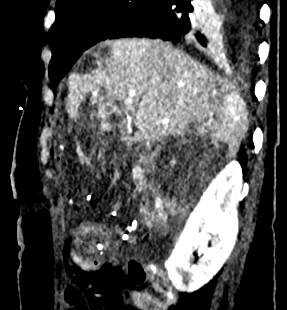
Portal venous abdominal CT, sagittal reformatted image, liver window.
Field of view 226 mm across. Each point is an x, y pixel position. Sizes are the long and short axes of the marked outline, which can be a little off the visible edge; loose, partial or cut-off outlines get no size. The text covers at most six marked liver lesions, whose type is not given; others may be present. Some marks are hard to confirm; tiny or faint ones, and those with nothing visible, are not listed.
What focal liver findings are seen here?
There are six marked areas on this plane; they are parts of four liver lesions. (1a) Large hypoattenuating part in the right lobe, at (181, 169). (1b) Large lobulated hypoattenuating part, mostly in the right hepatic lobe, at (89, 167). (2) 31 by 14 mm hypoattenuating mass in the right lobe, toward the front, abutting the liver capsule, at (89, 63). (1c) Hypoattenuating, poorly enhancing part, in the liver, at (85, 107). (3) Hypoattenuating lesion, 8 mm, in the right liver lobe, at (115, 120). (4) Hypoattenuating focal lesion in the right liver lobe, toward the front, at (101, 93). At this size, lesion 3 is too small to characterize.
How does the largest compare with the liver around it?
Part 1a is hypoattenuating to the liver parenchyma by about 45 HU (65 versus 110 HU). It enhances unevenly, from about 45 to 110 HU.